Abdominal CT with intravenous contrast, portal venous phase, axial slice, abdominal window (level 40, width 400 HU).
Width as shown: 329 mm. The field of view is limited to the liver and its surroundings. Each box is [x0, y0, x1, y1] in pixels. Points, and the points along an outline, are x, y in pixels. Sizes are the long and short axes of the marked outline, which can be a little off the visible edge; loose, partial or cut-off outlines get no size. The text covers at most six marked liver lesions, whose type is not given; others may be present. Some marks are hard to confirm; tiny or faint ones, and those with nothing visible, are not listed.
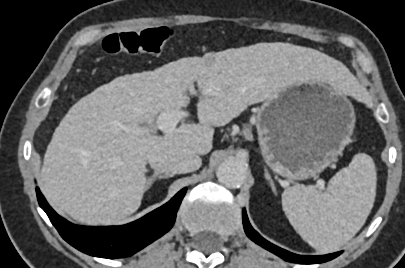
{"findings": "A round hypoattenuating lesion is seen in the left lobe, subcapsular; it measures about 11 x 9 mm on this slice.", "appearance": "Its attenuation is about 75 HU; the adjacent liver is about 100 HU.", "position": "[204, 54, 215, 66].", "impression": "Round hypoattenuating lesion in the left lobe, 1.1 cm on this slice."}